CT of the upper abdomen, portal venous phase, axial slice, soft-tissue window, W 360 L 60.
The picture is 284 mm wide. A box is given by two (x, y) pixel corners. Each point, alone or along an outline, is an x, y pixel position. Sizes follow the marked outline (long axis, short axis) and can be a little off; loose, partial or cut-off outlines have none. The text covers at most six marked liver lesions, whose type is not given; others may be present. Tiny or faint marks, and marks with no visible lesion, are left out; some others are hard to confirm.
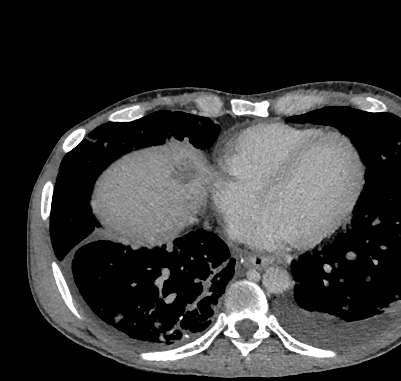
On this image: Hypoattenuating lesion in the liver. It is larger on the slices below. It is hypoattenuating to the liver parenchyma by about 30 HU (45 versus 75 HU). Location on the image: (185, 172).
Conclusion: Hypoattenuating lesion in the liver on this slice.